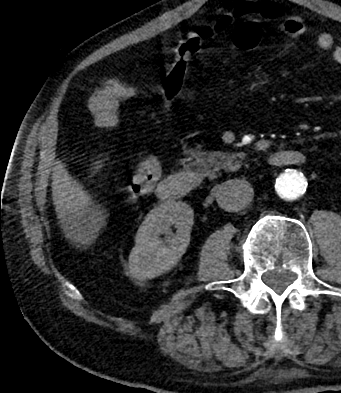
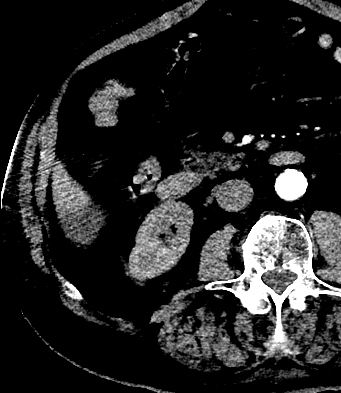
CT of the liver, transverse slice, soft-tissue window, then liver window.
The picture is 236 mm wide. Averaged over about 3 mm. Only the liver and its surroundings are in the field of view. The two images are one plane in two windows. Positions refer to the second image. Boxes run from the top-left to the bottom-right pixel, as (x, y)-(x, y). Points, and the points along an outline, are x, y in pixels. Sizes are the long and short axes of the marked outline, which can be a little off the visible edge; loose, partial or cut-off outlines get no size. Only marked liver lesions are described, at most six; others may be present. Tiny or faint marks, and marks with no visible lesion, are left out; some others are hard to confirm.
On this image: There is a rounded hypoattenuating focal lesion in the right liver lobe. This slice passes near its lower end. Its attenuation is about 15 HU; the adjacent liver is about 45 HU. Position: (82, 226).
Summary: Rounded hypoattenuating focal lesion in the right liver lobe.